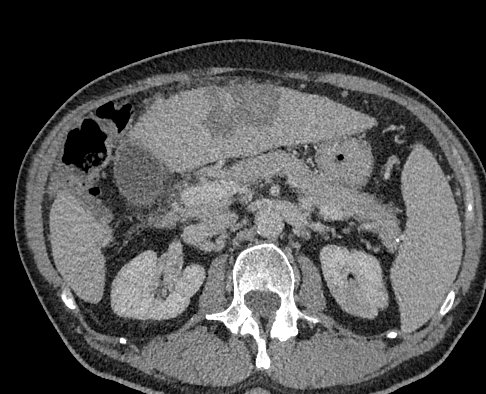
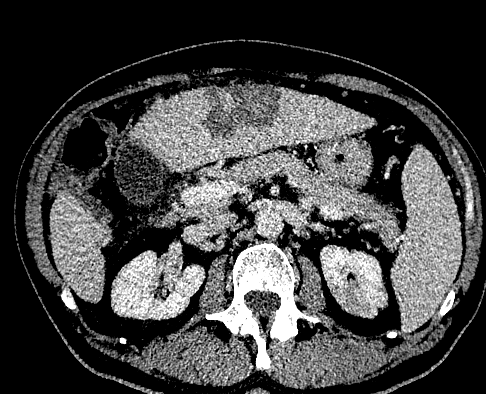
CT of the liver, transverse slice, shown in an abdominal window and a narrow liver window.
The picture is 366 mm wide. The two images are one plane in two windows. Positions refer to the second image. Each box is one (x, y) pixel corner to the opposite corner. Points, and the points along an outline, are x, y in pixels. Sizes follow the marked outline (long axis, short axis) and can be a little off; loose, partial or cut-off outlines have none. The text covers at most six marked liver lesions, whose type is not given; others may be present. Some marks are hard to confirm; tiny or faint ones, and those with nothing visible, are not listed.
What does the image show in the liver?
Large hypoattenuating mass in the left liver lobe, abutting the liver capsule. It is larger on the slices above.
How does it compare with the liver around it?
Its attenuation is about 45 HU; the adjacent liver is about 85 HU.
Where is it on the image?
Location on the image: (255, 103).